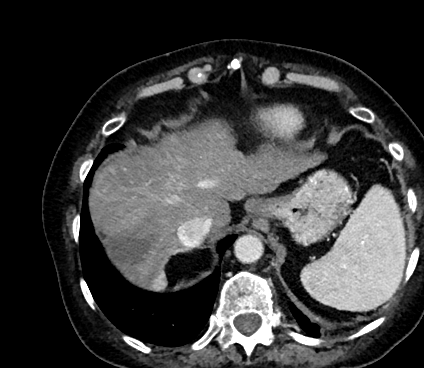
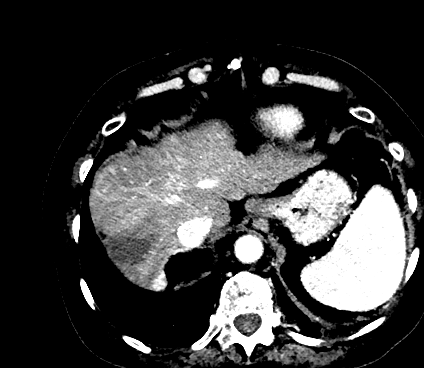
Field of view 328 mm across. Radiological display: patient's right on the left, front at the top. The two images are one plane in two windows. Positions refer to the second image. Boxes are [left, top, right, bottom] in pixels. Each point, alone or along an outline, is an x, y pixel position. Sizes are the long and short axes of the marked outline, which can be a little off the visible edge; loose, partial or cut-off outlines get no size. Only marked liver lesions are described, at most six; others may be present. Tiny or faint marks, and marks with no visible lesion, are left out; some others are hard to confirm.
Abdominal CT, axial image, soft-tissue window, then liver window.
This slice shows two marked liver lesions. (1) Hypoattenuating focal lesion, in the liver, at (130, 250). (2) Oval hyperattenuating focal lesion, 1.4 x 0.7 cm, in the liver, within [155, 275, 165, 290]. Lesion 1 measures about 20 HU against about 55 HU in the liver around it.